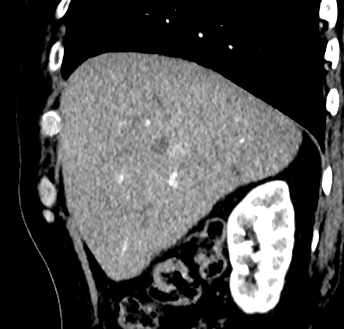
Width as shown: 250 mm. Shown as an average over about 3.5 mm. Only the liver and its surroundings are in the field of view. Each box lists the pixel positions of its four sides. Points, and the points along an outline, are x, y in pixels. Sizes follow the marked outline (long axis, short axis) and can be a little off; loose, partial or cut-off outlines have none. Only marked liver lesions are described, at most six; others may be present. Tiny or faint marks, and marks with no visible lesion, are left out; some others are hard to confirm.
CT abdomen, sagittal reformat, liver window.
Two marked liver lesions are seen on this plane. (1) 1.2 x 0.9 cm ovoid hypoattenuating lesion in the right liver lobe, outline (161, 138) (166, 139) (167, 145) (163, 152) (159, 153) (156, 152) (154, 147) (157, 140). (2) 0.8 x 0.6 cm hypoattenuating lesion in the right hepatic lobe, toward the back, outline (231, 167) (236, 167) (239, 171) (239, 174) (233, 174). Lesion 1 is hypoattenuating to the liver parenchyma by about 30 HU (40 versus 70 HU).